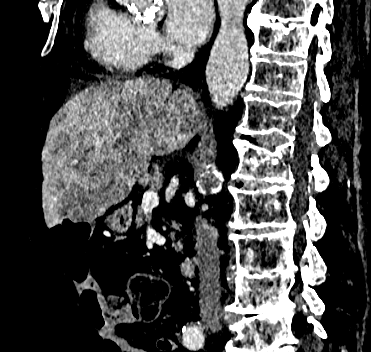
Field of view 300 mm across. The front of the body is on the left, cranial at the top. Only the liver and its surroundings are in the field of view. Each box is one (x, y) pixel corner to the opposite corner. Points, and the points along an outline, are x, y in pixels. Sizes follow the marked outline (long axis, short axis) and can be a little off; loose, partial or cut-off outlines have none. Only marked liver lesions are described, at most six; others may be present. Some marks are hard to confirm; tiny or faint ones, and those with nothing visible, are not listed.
Portal venous abdominal CT, sagittal reformat, liver window.
This plane shows three marked areas that join into one lesion outside it. (1a) Large hypoattenuating part mostly in the left hepatic lobe, at (86, 186). (1b) Mildly hypoattenuating part in the left liver lobe, at (91, 93). (1c) Hypoattenuating part, in the left hepatic lobe, at (113, 86). Part 1a is hypoattenuating to the liver parenchyma by about 25 HU (70 versus 95 HU). Its outline is notched, as when neighboring lesions touch.